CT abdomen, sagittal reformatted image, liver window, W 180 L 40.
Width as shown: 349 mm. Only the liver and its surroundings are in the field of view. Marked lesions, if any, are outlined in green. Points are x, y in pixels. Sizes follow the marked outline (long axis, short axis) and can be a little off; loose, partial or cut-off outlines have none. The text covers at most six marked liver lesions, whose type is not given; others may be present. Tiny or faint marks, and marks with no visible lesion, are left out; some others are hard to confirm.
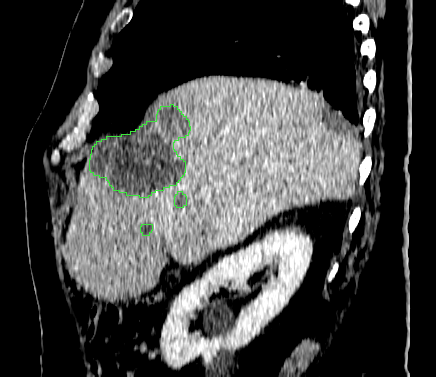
FINDINGS: One marked liver lesion appears as three separate parts on this plane. (1a) Hypoattenuating part, 8.7 x 5.4 cm overall, in the liver, subcapsular, at (140, 163). (1b) Ovoid hypoattenuating part, 1.2 x 0.9 cm, in the right hepatic lobe, at (180, 200). (1c) Hypoattenuating part, 1.0 x 0.8 cm, in the liver, at (145, 229). Part 1a measures about 20 HU against about 65 HU in the liver around it. It is heterogeneous, ranging from about -10 to 50 HU. It could be a cluster of lesions or two adjacent lesions that have merged.